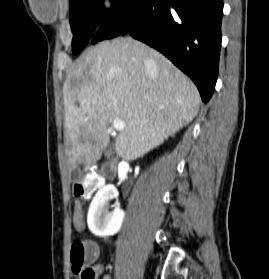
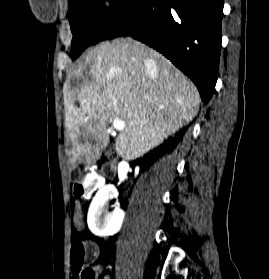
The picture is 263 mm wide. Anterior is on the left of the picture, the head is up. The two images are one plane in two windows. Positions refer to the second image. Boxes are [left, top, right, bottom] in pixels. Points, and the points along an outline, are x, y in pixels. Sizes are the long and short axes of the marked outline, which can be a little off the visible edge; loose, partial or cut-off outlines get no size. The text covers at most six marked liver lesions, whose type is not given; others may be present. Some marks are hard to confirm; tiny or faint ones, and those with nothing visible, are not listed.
Liver CT, sagittal reformatted image, shown in an abdominal window and a narrow liver window.
On this image: This plane shows at least four marked liver lesions. (1) Hypoattenuating mass in the liver, at (92, 142). Only its margin lies in this plane. (2) 28 by 17 mm oval hypoattenuating lesion in the liver, outline 85,66 87,66 89,68 89,71 93,76 93,81 91,81 90,83 87,83 81,89 77,89 76,91 74,91 73,89 71,89 69,87 68,82 72,76 75,76 76,74 78,74 80,70 82,68 84,68. (3) 7 mm hypoattenuating focal lesion in the liver, outline 75,100 78,100 79,105 74,105. (4) Hypoattenuating lesion, 7 mm, in the liver, outline 67,143 70,143 71,145 70,149 67,149 66,146. At this size, lesion 3 is too small to characterize. Lesion 1's attenuation is about 90 HU; the adjacent liver is about 110 HU.
Summary: Multiple liver lesions. All are hypoattenuating to the liver.